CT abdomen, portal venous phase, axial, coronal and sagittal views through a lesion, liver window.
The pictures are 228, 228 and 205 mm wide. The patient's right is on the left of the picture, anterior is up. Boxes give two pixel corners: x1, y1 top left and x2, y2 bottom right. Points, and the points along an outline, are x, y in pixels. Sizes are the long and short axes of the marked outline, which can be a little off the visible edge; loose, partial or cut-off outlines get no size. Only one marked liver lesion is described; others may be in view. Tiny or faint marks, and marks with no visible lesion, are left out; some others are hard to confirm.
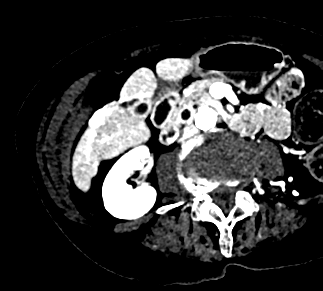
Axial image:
This slice shows a markedly hyperattenuating lesion in the right liver lobe, subcapsular, about 1.7 x 1.0 cm. It contains markedly hyperattenuating material (over 300 HU) at (98, 118). Its outline runs through 100,107 106,107 107,109 107,112 103,118 103,122 100,125 89,124 89,118.
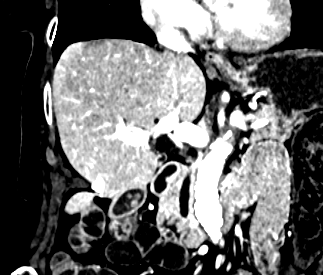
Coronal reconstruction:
0.9 cm. Its edge follows 95,180 102,180 103,189 95,190 92,188 92,183.
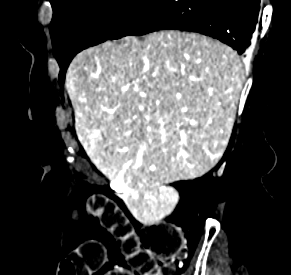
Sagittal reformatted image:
1.3 x 0.8 cm. Its edge follows 110,180 121,180 125,186 125,189 116,190 110,188.
IMPRESSION: The lesion spans 13 mm transverse, 14 mm anteroposterior and 8 mm craniocaudal, volume about 0.59 mL.